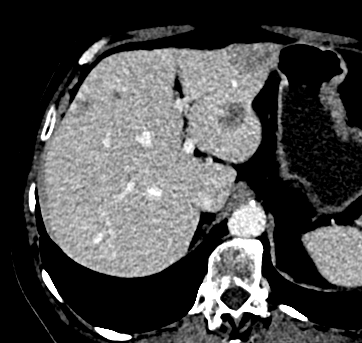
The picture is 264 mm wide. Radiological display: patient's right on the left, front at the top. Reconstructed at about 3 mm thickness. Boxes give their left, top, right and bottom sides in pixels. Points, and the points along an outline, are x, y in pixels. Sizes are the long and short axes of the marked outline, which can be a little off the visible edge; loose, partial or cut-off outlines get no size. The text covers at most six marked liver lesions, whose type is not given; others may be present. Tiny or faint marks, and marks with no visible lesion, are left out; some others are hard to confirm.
Liver CT, portal venous phase, transverse slice, narrow liver window (level 80, width 150 HU).
- Findings: Four focal liver lesions are marked on this slice. (1) Oval hypoattenuating mass lesion, 30 by 19 mm, in the left liver lobe, within left=231, top=46, right=271, bottom=70. (2) 22 by 19 mm round hypoattenuating lesion in the left lobe, within left=219, top=102, right=246, bottom=128. (3) 10 by 9 mm hypoattenuating lesion in the right liver lobe, toward the front, within left=78, top=99, right=90, bottom=110. (4) Hypoattenuating lesion, 6 by 4 mm, in the liver, within left=113, top=92, right=120, bottom=97. Lesion 4 is too small to characterize.
- Appearance: Lesion 1 measures about 80 HU against about 100 HU in the liver around it.
- Impression: Four liver lesions in both lobes, the largest 3.0 cm on this slice. All are hypoattenuating to the liver.